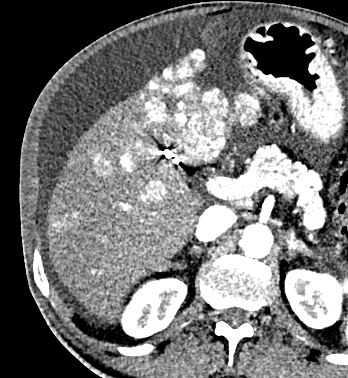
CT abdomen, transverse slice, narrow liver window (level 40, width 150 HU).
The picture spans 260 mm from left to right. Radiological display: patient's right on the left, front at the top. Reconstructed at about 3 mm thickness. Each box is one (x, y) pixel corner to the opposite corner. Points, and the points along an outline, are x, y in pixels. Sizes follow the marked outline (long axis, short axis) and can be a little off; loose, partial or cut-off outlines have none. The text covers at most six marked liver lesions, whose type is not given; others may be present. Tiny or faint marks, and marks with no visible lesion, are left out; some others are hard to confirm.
On this image: Four marked liver lesions are seen on this slice. (1) Large lobulated hyperattenuating mass mainly in the left lobe, at (185, 112). (2) Hyperattenuating lesion, 18 by 15 mm, in the right hepatic lobe, outline 151,181 160,181 163,184 163,194 161,198 157,201 148,201 145,198 145,187. (3) 18 by 12 mm hyperattenuating lesion in the right lobe, outline 95,156 101,156 112,167 112,171 110,174 106,176 100,176 93,171 93,158. (4) 10 by 9 mm hyperattenuating lesion in the right liver lobe, outline 122,156 128,156 131,159 131,163 129,166 123,167 120,164 120,158. Lesion 1 measures about 75 HU against about 25 HU in the liver around it. It is heterogeneous. Its outline is notched, as when neighboring lesions touch. A markedly hyperattenuating focus of over 1000 HU lies within it at (168, 151).
IMPRESSION: Multiple liver lesions in both lobes. All are hyperattenuating to the liver.